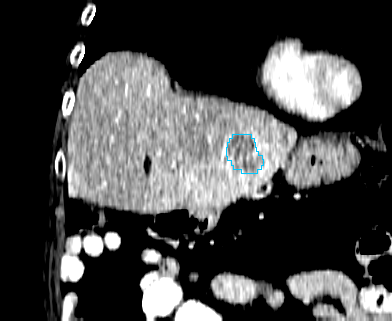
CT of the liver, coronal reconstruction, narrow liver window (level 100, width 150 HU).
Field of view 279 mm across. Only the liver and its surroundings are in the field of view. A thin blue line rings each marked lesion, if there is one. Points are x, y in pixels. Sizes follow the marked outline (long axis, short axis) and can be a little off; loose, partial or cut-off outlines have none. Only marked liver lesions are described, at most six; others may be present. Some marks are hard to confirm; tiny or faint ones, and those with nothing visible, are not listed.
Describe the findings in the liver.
A hypoattenuating lesion is seen in the left hepatic lobe; it measures about 31 by 22 mm on this plane.
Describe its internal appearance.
Its attenuation is about 115 HU; the adjacent liver is about 145 HU. It is heterogeneous, ranging from about 90 to 145 HU.